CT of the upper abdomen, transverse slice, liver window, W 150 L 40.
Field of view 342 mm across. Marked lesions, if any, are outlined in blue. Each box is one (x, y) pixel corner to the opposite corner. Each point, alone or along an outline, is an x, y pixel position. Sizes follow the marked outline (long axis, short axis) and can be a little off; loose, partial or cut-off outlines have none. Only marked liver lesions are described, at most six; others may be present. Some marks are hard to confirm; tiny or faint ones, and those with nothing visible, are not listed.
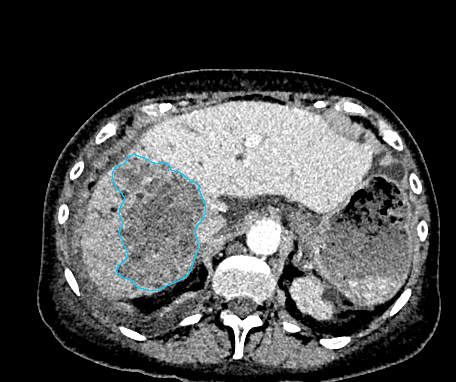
This slice shows a hypoattenuating mass lesion mainly in the right lobe, about 102 by 64 mm. Its attenuation is about 45 HU; the adjacent liver is about 65 HU.